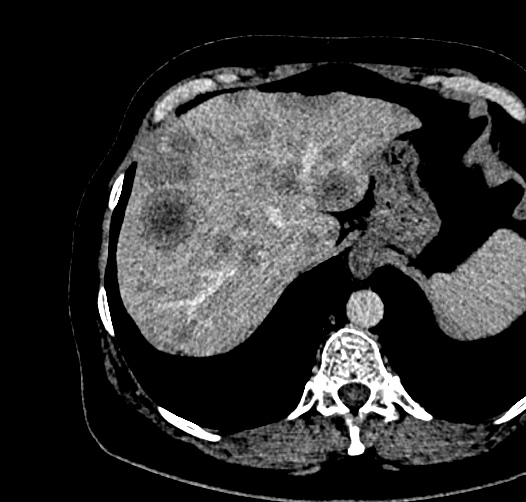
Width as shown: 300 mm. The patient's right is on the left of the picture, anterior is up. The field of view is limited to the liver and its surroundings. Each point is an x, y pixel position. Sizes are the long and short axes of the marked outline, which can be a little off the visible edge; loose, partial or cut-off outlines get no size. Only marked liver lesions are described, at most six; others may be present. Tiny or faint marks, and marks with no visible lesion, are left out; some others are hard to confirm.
CT of the liver, portal venous phase, axial slice, liver window, W 160 L 70.
There are at least 11 marked areas on this slice; they are parts of at least seven liver lesions. (1a) Lobulated hypoattenuating part in the right lobe, 7.4 x 3.5 cm overall, at (169, 216). (2) 2.8 x 2.2 cm hypoattenuating, poorly enhancing lesion in the left liver lobe, abutting the liver capsule, at (334, 189). (3a) Hypoattenuating part, in the liver, at (286, 180). (3b) Lobulated hypoattenuating part mostly in the right hepatic lobe, 3.0 x 1.5 cm overall, at (247, 250). (4a) 3.2 x 1.1 cm hypoattenuating part in the left hepatic lobe, subcapsular, at (300, 105). (1b) Oval mildly hypoattenuating part, 1.7 x 1.3 cm, in the liver, at (261, 131). Part 1a is hypoattenuating to the liver parenchyma by about 25 HU (55 versus 80 HU). It could be a cluster of lesions or two adjacent lesions that have merged.